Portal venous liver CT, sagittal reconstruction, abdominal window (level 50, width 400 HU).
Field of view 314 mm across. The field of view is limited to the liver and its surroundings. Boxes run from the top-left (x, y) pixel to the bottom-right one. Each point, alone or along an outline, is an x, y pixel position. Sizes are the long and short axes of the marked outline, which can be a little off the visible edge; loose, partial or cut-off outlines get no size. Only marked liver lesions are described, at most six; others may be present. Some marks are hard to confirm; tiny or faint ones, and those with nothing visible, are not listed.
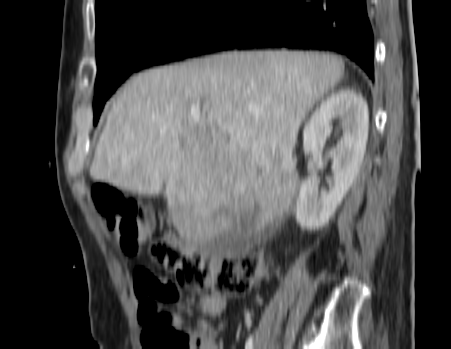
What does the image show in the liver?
There is a large hypoattenuating mass in the liver.
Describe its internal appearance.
Its attenuation is about 85 HU; the adjacent liver is about 115 HU. It is partially enhancing, ranging from about 30 to 110 HU. It could be a cluster of lesions or two adjacent lesions that have merged.
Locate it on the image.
It lies at (222, 198).